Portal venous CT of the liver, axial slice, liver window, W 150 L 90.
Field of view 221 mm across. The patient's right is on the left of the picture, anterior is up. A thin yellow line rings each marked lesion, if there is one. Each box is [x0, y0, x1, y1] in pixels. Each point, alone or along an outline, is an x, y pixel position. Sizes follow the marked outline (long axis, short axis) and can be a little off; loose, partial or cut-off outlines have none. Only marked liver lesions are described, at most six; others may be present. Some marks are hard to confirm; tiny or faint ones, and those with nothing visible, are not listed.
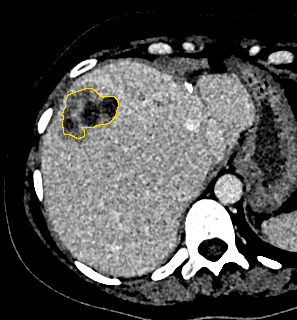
- Findings: There is a hypoattenuating mass in the right liver lobe, anteriorly, measuring about 46 by 30 mm.
- Appearance: It measures about 55 HU against about 110 HU in the liver around it. It enhances only in part, measuring from about 15 to 95 HU.
- Impression: Hypoattenuating mass in the right liver lobe, up to 4.6 cm here.